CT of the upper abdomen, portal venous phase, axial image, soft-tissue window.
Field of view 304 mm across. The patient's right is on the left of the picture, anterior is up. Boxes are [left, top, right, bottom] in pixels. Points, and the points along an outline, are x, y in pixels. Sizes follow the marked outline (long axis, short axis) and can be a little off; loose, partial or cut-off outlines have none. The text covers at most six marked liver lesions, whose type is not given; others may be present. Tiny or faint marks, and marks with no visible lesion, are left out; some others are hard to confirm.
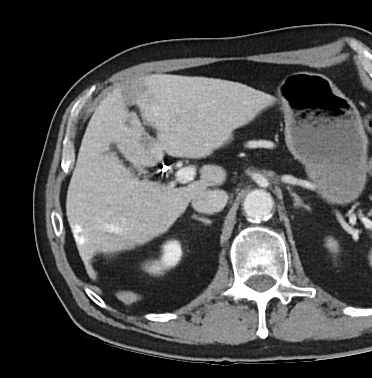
- Findings: This slice shows at least four marked liver lesions. (1) Hypoattenuating lesion in the right hepatic lobe, toward the front, at (136, 90). This slice passes near its lower end. (2) Hyperattenuating focal lesion in the right hepatic lobe, subcapsular, at (79, 233). (3) Hypoattenuating focal lesion in the right hepatic lobe, at (146, 143). (4) Hypoattenuating focal lesion, in the right liver lobe, toward the front, at (128, 123).
- Appearance: Lesion 1's attenuation is about 75 HU; the adjacent liver is about 110 HU.
- Impression: Multiple liver lesions in the right lobe.